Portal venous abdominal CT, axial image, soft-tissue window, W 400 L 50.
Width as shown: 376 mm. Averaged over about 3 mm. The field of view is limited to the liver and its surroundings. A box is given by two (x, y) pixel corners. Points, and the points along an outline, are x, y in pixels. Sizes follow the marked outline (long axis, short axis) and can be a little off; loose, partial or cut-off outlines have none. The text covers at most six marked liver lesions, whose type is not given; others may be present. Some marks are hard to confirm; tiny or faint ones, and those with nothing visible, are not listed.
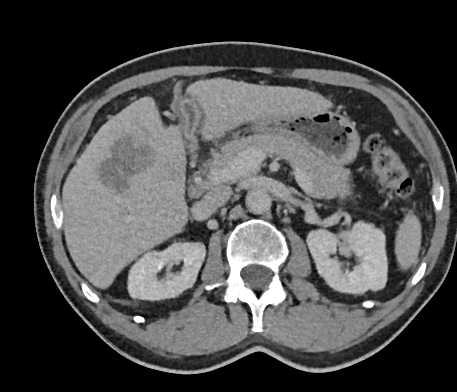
On this image: This slice shows a poorly enhancing, hypoattenuating lesion in the right liver lobe. It is larger on the slices above. Its attenuation is about 40 HU; the adjacent liver is about 90 HU. Position: (128, 157).
Summary: Poorly enhancing, hypoattenuating lesion in the right liver lobe.